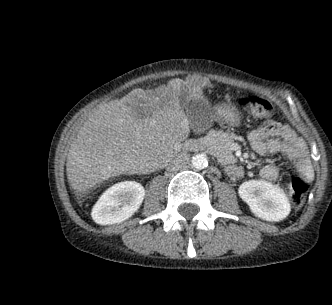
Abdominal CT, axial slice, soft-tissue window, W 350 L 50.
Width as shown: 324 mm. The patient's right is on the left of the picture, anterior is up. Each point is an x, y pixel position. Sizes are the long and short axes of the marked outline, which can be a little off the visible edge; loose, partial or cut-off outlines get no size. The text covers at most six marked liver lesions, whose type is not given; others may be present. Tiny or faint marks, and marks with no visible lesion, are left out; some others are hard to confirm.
Description: Ovoid hypoattenuating lesion in the liver, about 48 by 29 mm. Its attenuation is about 55 HU; the adjacent liver is about 80 HU.
Conclusion: Ovoid hypoattenuating lesion in the liver, up to 4.8 cm here.